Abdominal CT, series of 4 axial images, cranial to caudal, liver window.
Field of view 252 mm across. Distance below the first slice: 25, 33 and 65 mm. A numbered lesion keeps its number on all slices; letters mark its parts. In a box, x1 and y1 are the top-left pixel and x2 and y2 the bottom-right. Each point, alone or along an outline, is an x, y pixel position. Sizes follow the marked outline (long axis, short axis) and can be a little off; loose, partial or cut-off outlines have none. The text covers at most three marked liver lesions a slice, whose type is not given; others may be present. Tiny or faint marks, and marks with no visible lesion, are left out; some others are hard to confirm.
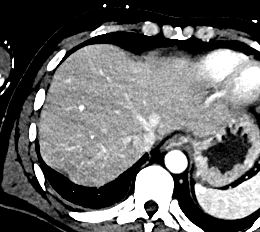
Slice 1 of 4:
No marked lesion here. Liver attenuation is about 115 HU.
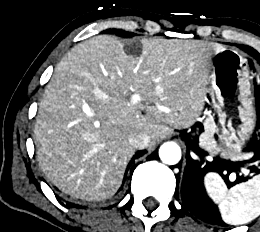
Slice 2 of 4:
(1) Round hypoattenuating focal lesion in the left lobe, about 1.9 x 1.8 cm. It is hypoattenuating to the liver parenchyma by about 70 HU (50 versus 120 HU). Its margin is well defined. Its bounding box is x1=124 y1=39 x2=142 y2=56.
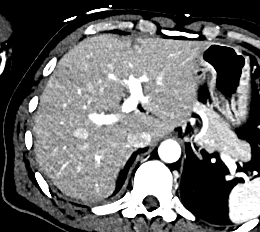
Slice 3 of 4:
(1) There is a hypoattenuating lesion in the left lobe. It is larger on the slices above. It lies at (134, 43).
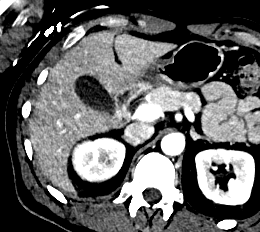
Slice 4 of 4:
No marked lesion here. The liver measures about 110 HU.
Conclusion: One liver lesion is marked in the scan in the left lobe. It has a longest axial diameter of 19 mm over all slices, spans 15 mm from top to bottom and holds about 2.7 mL.